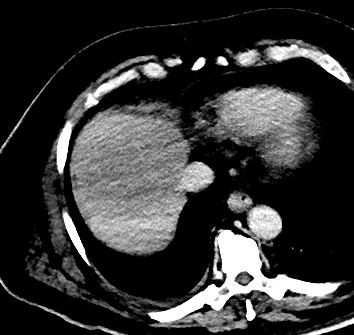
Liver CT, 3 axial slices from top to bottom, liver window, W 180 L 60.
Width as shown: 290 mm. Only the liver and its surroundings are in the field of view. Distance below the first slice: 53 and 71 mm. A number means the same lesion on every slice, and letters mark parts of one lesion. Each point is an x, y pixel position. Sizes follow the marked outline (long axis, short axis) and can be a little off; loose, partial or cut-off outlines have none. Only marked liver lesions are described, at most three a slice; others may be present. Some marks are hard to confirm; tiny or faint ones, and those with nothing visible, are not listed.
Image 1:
No liver lesion is outlined on this slice. Liver attenuation is about 70 HU.
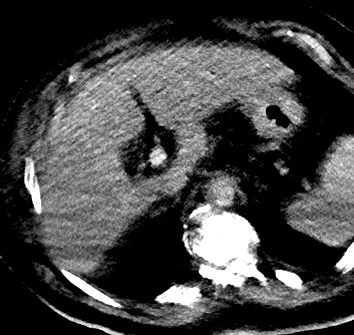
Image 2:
No marked lesion here. Liver attenuation is about 65 HU.
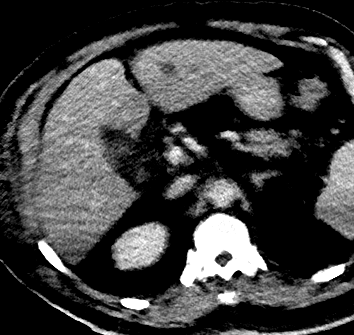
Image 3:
(1) Hypoattenuating lesion in the liver, about 1.3 x 1.1 cm. It is hypoattenuating to the liver parenchyma by about 50 HU (25 versus 75 HU). Position: (168, 68).
Impression: One marked liver lesion is seen on these slices. It spans 14 mm transverse, 11 mm anteroposterior and 11 mm craniocaudal, volume about 0.9 mL.